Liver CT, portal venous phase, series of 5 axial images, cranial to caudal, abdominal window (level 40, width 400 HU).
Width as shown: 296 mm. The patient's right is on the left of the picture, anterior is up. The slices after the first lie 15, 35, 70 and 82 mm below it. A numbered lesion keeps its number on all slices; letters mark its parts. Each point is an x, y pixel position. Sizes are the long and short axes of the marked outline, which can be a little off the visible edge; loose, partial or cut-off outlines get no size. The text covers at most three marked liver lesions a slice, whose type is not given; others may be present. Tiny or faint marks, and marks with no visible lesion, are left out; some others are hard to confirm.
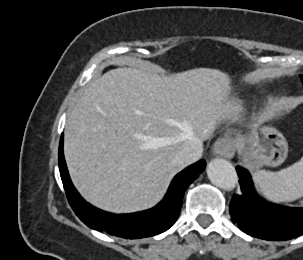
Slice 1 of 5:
No marked lesion here. Liver attenuation is about 85 HU.
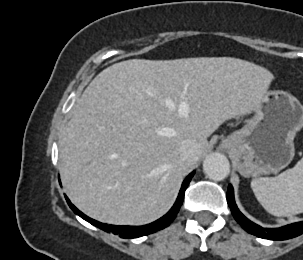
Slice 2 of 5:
No liver lesion is outlined on this slice. The liver measures about 85 HU.
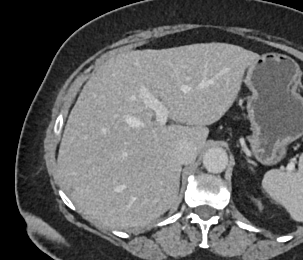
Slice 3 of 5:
(1) There is a hypoattenuating focal lesion in the right liver lobe, toward the back, measuring about 8 x 6 mm. It is too small to characterize. Location on the image: (69, 190).
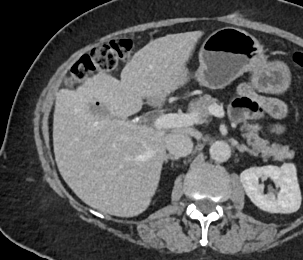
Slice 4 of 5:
(2) There is an oval poorly enhancing, hypoattenuating focal lesion in the right lobe, measuring about 20 x 13 mm. Its attenuation is about 45 HU; the adjacent liver is about 100 HU.
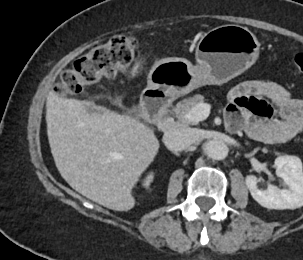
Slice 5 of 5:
(2) An ovoid poorly enhancing, hypoattenuating lesion is seen in the right hepatic lobe, abutting the liver capsule; it measures about 19 x 10 mm on this slice. It is hypoattenuating to the liver parenchyma by about 50 HU (45 versus 95 HU). Location on the image: (91, 109).
Impression: Two marked liver lesions are seen on these slices in the right lobe. The largest is 2.2 x 2.0 x 2.5 cm in extent (transverse x anteroposterior x craniocaudal), about 3.9 mL.